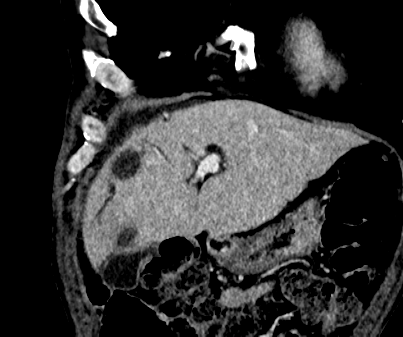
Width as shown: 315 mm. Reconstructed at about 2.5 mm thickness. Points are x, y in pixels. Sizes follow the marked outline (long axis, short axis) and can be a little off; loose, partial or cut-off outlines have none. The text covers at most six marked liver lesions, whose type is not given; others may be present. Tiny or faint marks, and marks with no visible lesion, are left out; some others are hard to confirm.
CT of the upper abdomen with intravenous contrast, portal venous phase, coronal reconstruction, narrow liver window (level 80, width 150 HU).
FINDINGS: Two marked liver lesions are seen on this plane. (1) Oval hypoattenuating focal lesion mostly in the right hepatic lobe, at (127, 163). This plane passes near its edge. (2) 20 by 18 mm rounded poorly enhancing, hypoattenuating focal lesion in the right hepatic lobe, at (125, 237). Lesion 1 measures about 30 HU against about 90 HU in the liver around it.
Summary: Two liver lesions in the right lobe on this plane.